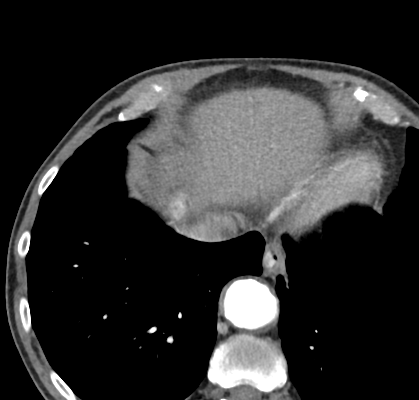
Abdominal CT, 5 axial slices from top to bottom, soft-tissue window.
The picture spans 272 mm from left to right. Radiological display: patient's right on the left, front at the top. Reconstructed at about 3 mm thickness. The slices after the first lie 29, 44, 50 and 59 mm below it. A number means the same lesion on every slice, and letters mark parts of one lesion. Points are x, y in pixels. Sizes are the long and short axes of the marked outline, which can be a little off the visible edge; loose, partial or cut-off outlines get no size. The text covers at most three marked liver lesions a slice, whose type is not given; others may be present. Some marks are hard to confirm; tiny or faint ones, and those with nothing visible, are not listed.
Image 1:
(1) A round hyperattenuating focal lesion is seen in the liver; it measures about 1.5 x 1.3 cm on this slice. Its attenuation is about 105 HU; the adjacent liver is about 45 HU.
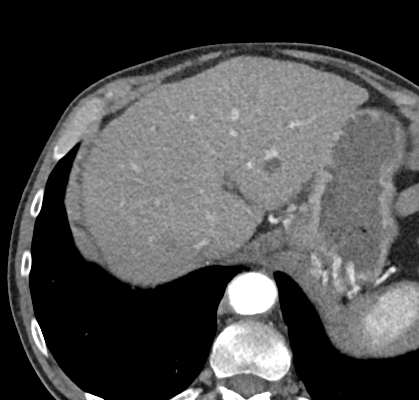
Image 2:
(2) This slice shows a hypoattenuating lesion in the left liver lobe, about 1.2 x 1.0 cm. Its attenuation is about 10 HU; the adjacent liver is about 70 HU. Its margin is well defined. Position: (272, 165).
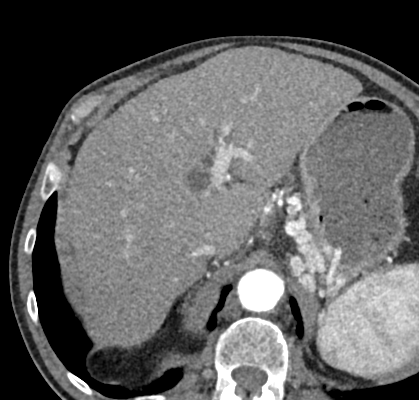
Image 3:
(3) There is a hypoattenuating focal lesion in the liver, measuring about 1.6 x 1.5 cm. Its attenuation is about 10 HU; the adjacent liver is about 65 HU. It is well circumscribed.
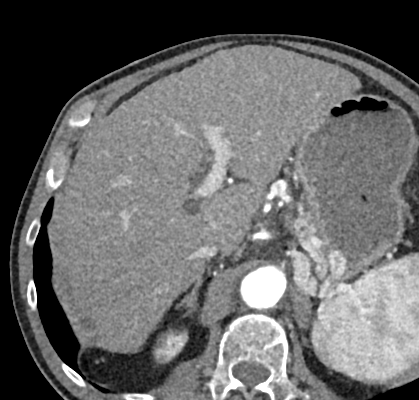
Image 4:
Three focal liver lesions are marked on this slice. (4) 1.2 x 1.0 cm hypoattenuating lesion in the liver, at (191, 207). (3) Hypoattenuating focal lesion in the liver, at (196, 178). (5) 1.0 x 0.9 cm hypoattenuating lesion in the right hepatic lobe, posteriorly, at (86, 323). Lesion 4's attenuation is about 10 HU; the adjacent liver is about 70 HU. It is well defined.
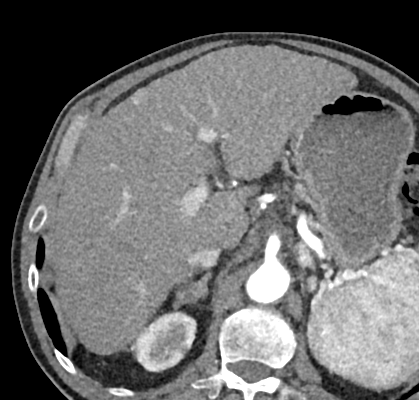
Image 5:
(6) There is an oval hyperattenuating lesion in the liver, measuring about 1.3 x 0.8 cm. It measures about 100 HU against about 60 HU in the liver around it. It lies at (141, 95).
Summary: These slices show six marked liver lesions in both lobes.